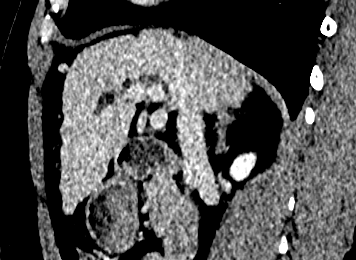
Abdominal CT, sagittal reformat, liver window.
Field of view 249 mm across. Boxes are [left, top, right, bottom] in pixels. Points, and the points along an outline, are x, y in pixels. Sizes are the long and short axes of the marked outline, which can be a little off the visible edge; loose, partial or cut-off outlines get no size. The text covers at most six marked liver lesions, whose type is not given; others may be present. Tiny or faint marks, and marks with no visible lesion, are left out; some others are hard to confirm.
Hypoattenuating lesion in the liver, about 18 x 11 mm. It is hypoattenuating to the liver parenchyma by about 85 HU (10 versus 95 HU). It is well defined. Outline: 104,92 112,92 114,94 114,102 112,105 107,106 97,113 97,102 101,94.